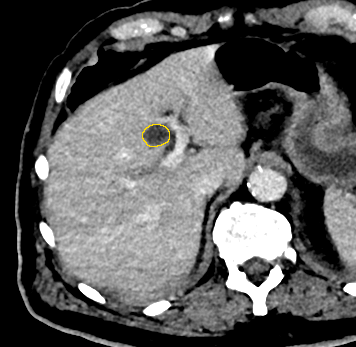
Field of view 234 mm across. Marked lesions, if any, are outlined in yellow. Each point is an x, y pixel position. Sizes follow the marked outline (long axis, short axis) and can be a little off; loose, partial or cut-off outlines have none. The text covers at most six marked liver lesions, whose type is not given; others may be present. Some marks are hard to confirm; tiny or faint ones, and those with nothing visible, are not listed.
CT of the upper abdomen, portal venous phase, axial slice, liver window.
Description: This slice shows a hypoattenuating focal lesion in the right lobe, about 1.7 x 1.4 cm. It measures about 20 HU against about 100 HU in the liver around it. It is well defined.
Conclusion: Hypoattenuating focal lesion in the right lobe, 1.7 cm on this slice.